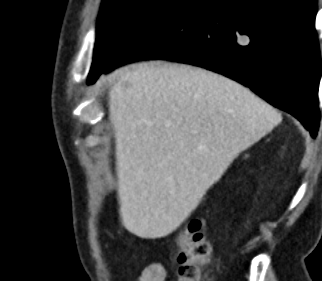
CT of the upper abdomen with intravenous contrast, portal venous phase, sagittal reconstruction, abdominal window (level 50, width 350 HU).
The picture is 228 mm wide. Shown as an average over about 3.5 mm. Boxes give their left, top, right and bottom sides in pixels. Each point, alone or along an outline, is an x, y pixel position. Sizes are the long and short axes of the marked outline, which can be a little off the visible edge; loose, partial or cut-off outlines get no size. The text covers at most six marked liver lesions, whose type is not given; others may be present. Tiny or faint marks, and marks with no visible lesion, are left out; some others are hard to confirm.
- Findings: A hypoattenuating lesion is seen in the right liver lobe; it measures about 7 mm on this plane. It is too small to characterize.
- Position: Its edge follows (126, 81) (130, 82) (131, 85) (128, 88) (123, 88) (122, 82).
- Impression: Hypoattenuating lesion, 7 mm, in the right liver lobe.